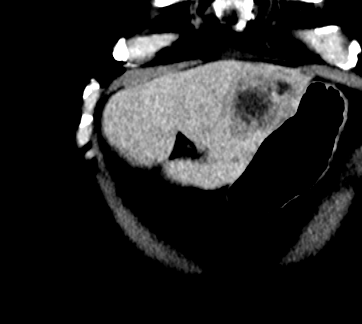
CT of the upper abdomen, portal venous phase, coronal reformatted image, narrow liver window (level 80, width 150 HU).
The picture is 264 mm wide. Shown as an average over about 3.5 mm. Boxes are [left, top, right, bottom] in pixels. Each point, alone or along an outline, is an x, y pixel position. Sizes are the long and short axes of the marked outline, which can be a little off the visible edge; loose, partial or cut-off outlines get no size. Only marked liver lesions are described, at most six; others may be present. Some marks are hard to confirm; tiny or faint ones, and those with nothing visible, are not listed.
- Findings: A hypoattenuating mass lesion is seen in the left liver lobe; it measures about 56 by 43 mm on this plane.
- Appearance: It is hypoattenuating to the liver parenchyma by about 35 HU (65 versus 100 HU). It enhances only in part, measuring from about 25 to 90 HU.
- Position: Its bounding box is [228, 70, 292, 137].
- Impression: Hypoattenuating mass lesion, 5.6 cm, in the left liver lobe.